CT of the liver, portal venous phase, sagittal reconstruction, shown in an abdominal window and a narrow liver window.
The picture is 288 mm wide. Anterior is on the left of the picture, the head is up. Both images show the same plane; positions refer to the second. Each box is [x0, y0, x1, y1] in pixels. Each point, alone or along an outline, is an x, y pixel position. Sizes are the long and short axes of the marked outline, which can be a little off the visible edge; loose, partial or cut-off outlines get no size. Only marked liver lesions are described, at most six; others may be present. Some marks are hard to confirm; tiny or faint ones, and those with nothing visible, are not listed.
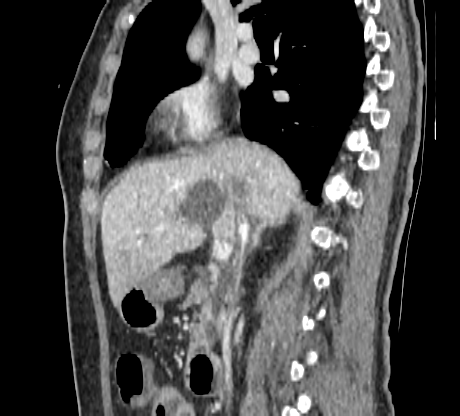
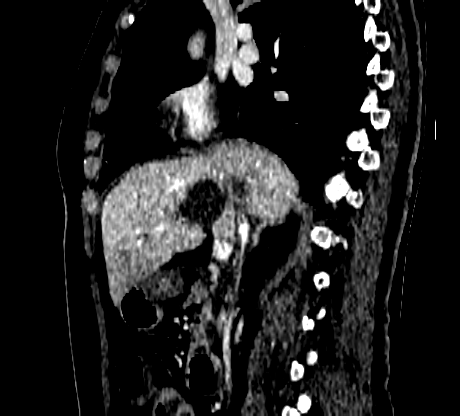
- Findings: A hypoattenuating mass lesion is seen in the liver; it measures about 47 by 27 mm on this plane.
- Appearance: It is hypoattenuating to the liver parenchyma by about 95 HU (30 versus 125 HU). It enhances only in part, measuring from about 5 to 95 HU. It is well circumscribed.
- Position: It lies within [180, 176, 249, 226].
- Impression: Hypoattenuating mass lesion in the liver, up to 4.7 cm here.